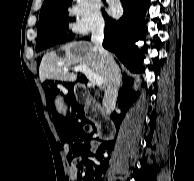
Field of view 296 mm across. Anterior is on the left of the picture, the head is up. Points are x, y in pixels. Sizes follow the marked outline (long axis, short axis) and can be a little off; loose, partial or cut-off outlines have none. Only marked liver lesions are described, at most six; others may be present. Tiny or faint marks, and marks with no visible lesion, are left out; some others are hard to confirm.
Portal venous liver CT, sagittal reconstruction, narrow liver window (level 80, width 150 HU).
On this image: Two focal liver lesions are marked on this plane. (1) Slightly hypoattenuating mass lesion, 32 x 24 mm, mainly in the left lobe, at (80, 49). (2) Oval poorly enhancing, hypoattenuating lesion, 18 x 13 mm, in the left lobe, at (61, 53). Lesion 1's attenuation is about 75 HU; the adjacent liver is about 90 HU.
Conclusion: Multiple liver lesions in the left lobe, up to 3.2 cm here.